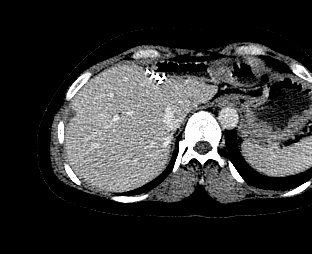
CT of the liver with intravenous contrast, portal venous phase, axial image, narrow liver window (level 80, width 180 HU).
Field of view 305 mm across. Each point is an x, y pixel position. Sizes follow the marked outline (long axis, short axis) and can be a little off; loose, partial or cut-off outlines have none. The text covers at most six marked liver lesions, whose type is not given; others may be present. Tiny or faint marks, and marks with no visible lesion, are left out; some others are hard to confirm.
Hypoattenuating lesion in the right lobe. Location on the image: (70, 113).